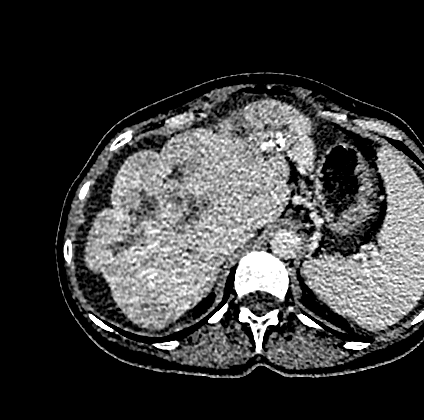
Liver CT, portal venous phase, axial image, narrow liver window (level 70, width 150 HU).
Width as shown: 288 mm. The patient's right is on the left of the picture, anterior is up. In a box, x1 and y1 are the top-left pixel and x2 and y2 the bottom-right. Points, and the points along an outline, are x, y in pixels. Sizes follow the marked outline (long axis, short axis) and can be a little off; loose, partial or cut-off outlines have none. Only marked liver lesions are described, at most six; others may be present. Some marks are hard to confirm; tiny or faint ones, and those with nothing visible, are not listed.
At least two marked liver lesions are seen on this slice. (1) Large hypoattenuating lesion, mainly in the right lobe, at (152, 189). (2) Poorly enhancing, hypoattenuating lesion, in the left lobe, at (243, 131). Lesion 1 is hypoattenuating to the liver parenchyma by about 20 HU (75 versus 95 HU). It enhances only in part, measuring from about 35 to 110 HU. It could be a cluster of lesions or two adjacent lesions that have merged.